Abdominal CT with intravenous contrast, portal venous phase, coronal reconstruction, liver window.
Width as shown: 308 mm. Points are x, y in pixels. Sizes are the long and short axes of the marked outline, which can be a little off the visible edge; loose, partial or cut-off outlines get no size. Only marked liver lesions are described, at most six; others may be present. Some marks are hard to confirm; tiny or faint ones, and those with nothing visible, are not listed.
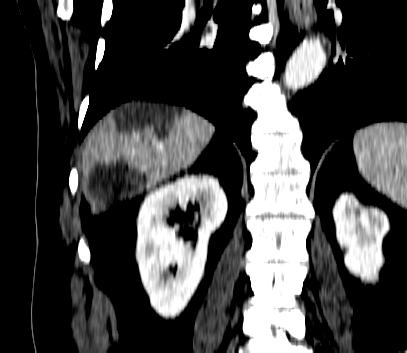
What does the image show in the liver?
One marked liver lesion appears as two separate parts on this plane. (1a) Hypoattenuating part, 49 x 35 mm, in the right liver lobe, subcapsular, at (106, 185). (1b) Hypoattenuating, poorly enhancing part, 52 x 28 mm, in the right liver lobe, subcapsular, at (153, 117).
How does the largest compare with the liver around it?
Part 1a's attenuation is about 30 HU; the adjacent liver is about 85 HU.